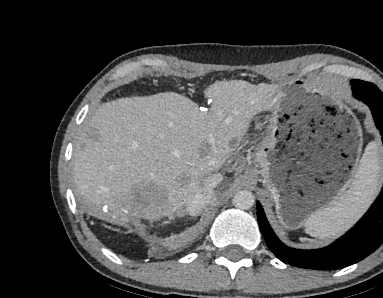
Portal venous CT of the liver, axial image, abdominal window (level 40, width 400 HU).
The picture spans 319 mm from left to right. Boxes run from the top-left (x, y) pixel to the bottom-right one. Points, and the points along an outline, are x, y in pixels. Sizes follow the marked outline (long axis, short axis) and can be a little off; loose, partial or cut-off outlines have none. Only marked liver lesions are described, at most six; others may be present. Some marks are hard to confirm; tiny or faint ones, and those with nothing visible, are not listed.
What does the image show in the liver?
Five marked liver lesions are seen on this slice. (1) Hypoattenuating lesion, in the right liver lobe, toward the back, at (145, 198). (2) 14 by 12 mm hypoattenuating focal lesion in the right hepatic lobe, within (85, 126) to (99, 141). (3) 14 by 12 mm hypoattenuating, poorly enhancing focal lesion in the liver, within (197, 142) to (211, 157). (4) 13 by 10 mm hypoattenuating, poorly enhancing lesion in the liver, within (176, 174) to (190, 186). (5) 9 mm hypoattenuating focal lesion in the liver, within (228, 138) to (237, 147). At this size, lesion 5 is too small to characterize.
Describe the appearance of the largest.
Lesion 1 is hypoattenuating to the liver parenchyma by about 30 HU (60 versus 90 HU).